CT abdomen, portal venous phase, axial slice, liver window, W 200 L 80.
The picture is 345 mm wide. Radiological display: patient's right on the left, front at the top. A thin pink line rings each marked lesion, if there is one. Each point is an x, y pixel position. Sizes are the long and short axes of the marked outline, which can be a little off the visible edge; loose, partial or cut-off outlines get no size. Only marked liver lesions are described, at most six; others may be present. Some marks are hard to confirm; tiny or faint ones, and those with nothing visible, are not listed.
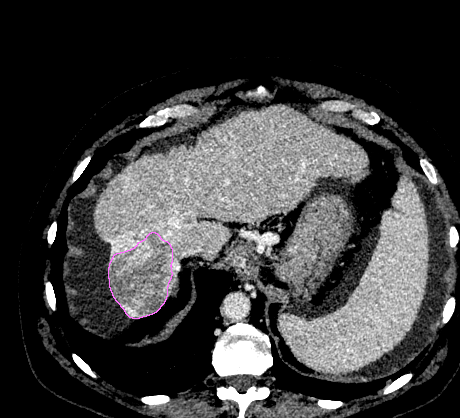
An ovoid hypoattenuating lesion is seen mainly in the right lobe, subcapsular; it measures about 6.5 x 4.6 cm on this slice. Its attenuation is about 90 HU; the adjacent liver is about 120 HU. It shows heterogeneous contrast enhancement, from about 60 to 130 HU.